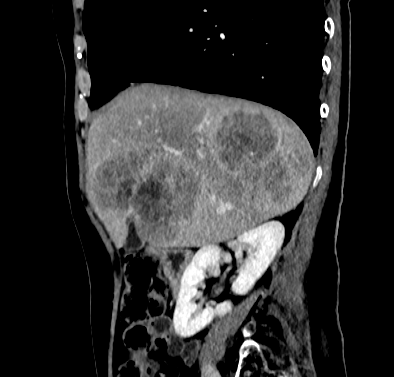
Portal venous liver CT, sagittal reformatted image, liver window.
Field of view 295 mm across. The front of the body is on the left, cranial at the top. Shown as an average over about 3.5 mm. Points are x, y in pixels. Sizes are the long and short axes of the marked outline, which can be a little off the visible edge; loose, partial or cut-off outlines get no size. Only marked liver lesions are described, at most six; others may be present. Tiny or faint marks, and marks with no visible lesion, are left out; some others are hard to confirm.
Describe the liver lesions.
This plane shows at least two marked liver lesions. (1) 8.0 x 7.1 cm hypoattenuating lesion in the liver, at (162, 194). (2) Large hypoattenuating mass, in the right hepatic lobe, at (246, 144).
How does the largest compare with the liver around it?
Lesion 1's attenuation is about 65 HU; the adjacent liver is about 85 HU.